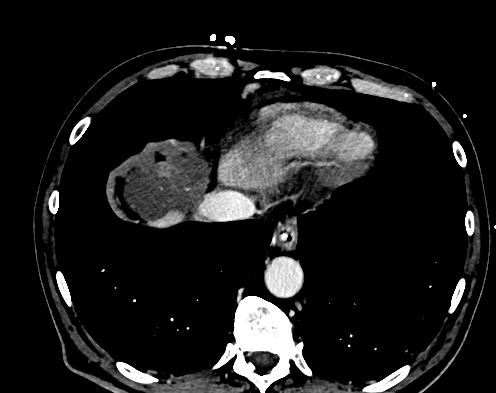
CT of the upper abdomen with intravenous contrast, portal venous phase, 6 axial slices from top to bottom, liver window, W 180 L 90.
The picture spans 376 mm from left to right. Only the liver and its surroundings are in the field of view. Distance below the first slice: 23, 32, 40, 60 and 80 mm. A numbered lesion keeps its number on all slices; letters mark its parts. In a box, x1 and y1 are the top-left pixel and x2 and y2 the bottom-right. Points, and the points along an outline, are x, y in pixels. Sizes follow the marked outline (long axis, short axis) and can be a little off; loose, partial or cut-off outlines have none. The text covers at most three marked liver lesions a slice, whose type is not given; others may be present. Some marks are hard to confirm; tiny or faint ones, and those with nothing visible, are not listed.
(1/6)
(1) This slice shows a poorly enhancing, hypoattenuating lesion in the liver. Its attenuation is about 50 HU; the adjacent liver is about 100 HU. It lies at (162, 190).
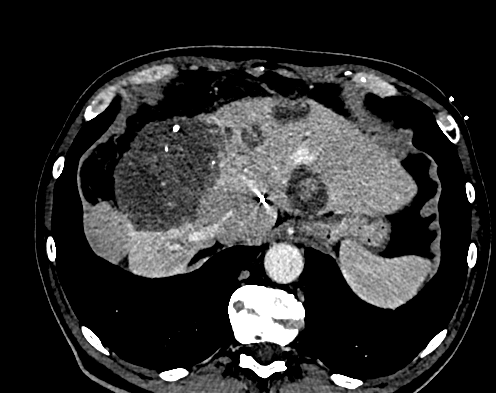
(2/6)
Four marked liver lesions are seen on this slice. (1) Large hypoattenuating, poorly enhancing mass lesion in the liver, at (160, 182). (2) Hypoattenuating mass lesion, 38 by 31 mm, in the left liver lobe, within x1=286 y1=165 x2=327 y2=213. (3) Hypoattenuating mass lesion in the left hepatic lobe, subcapsular, at (293, 107). Lesion 1 is hypoattenuating to the liver parenchyma by about 55 HU (45 versus 100 HU).
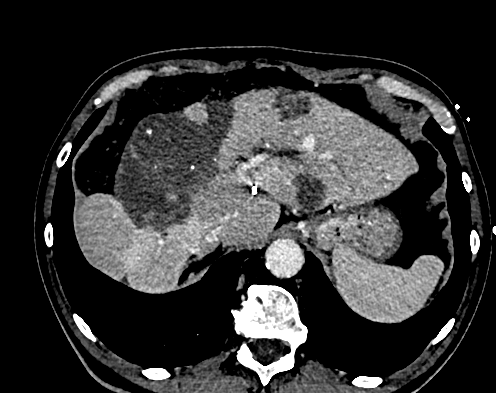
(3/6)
This slice shows three marked liver lesions. (1) 117 by 65 mm hypoattenuating, poorly enhancing mass lesion in the liver, subcapsular, within x1=117 y1=101 x2=233 y2=229. (2) 28 by 25 mm hypoattenuating focal lesion in the left hepatic lobe, within x1=293 y1=174 x2=325 y2=208. (3) Round poorly enhancing, hypoattenuating lesion, 28 by 24 mm, in the left hepatic lobe, abutting the liver capsule, within x1=274 y1=89 x2=310 y2=120. Lesion 1 measures about 45 HU against about 105 HU in the liver around it. It is well defined.
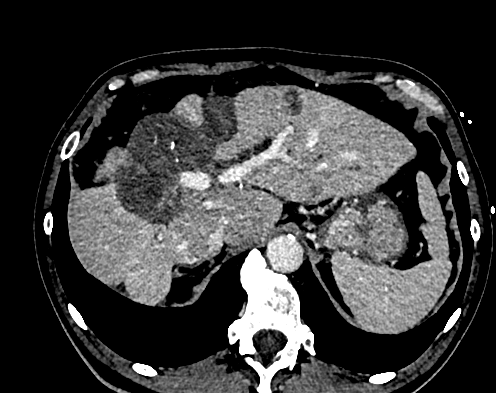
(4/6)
This slice shows at least three marked liver lesions. (1) Hypoattenuating, poorly enhancing lesion, 114 by 61 mm overall, in the liver, outline 218,97 225,97 230,104 234,119 232,133 222,139 207,139 203,145 202,161 178,173 177,186 183,210 166,224 155,224 126,209 118,198 114,178 137,127 151,117 176,116 192,128 200,128 204,122 204,104. (3) 20 by 13 mm oval hypoattenuating, poorly enhancing lesion in the left liver lobe, within x1=283 y1=89 x2=301 y2=114. (2) Hypoattenuating lesion, in the left lobe, at (314, 192). This slice passes near its lower end. Lesion 1 is hypoattenuating to the liver parenchyma by about 55 HU (45 versus 100 HU). Its outline is notched, as when neighboring lesions touch.
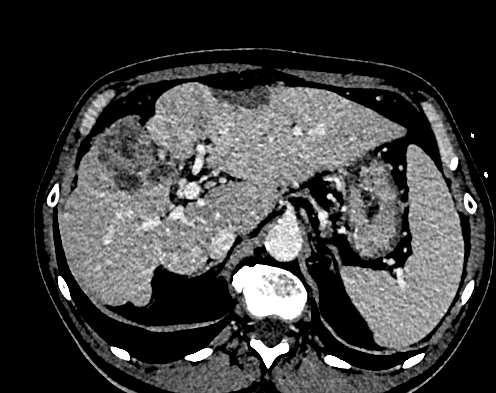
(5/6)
One marked liver lesion appears as two separate parts on this slice. (1a) Hypoattenuating part, 64 by 54 mm, mostly in the right hepatic lobe, within x1=96 y1=119 x2=173 y2=193. (1b) Poorly enhancing, hypoattenuating part, 40 by 18 mm, in the left lobe, subcapsular, within x1=217 y1=86 x2=269 y2=108. Part 1a's attenuation is about 65 HU; the adjacent liver is about 100 HU. It enhances only in part, measuring from about 30 to 95 HU.
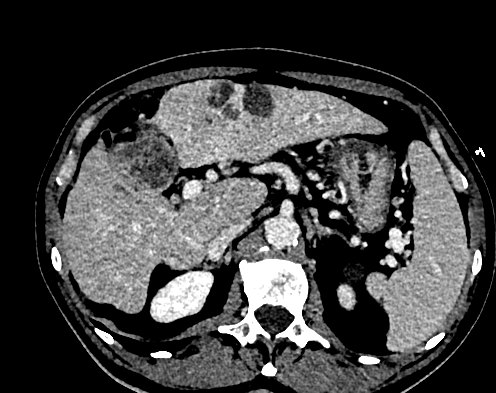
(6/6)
One marked liver lesion appears as three separate parts on this slice. (1a) Hypoattenuating part mainly in the right lobe, at (149, 162). (1b) 28 by 24 mm hypoattenuating part in the left lobe, within x1=243 y1=84 x2=273 y2=117. (1c) 31 by 22 mm hypoattenuating part in the left hepatic lobe, within x1=208 y1=82 x2=238 y2=119. Part 1a's attenuation is about 55 HU; the adjacent liver is about 105 HU. It is partially enhancing, ranging from about 30 to 95 HU.
IMPRESSION: Four marked liver lesions are seen on these slices in both lobes.